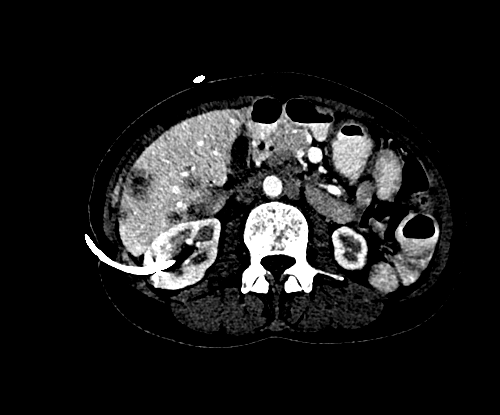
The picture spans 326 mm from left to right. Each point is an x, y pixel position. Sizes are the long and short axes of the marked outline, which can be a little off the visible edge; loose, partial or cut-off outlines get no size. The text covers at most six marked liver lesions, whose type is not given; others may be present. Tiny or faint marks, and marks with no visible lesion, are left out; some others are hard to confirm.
Abdominal CT, portal venous phase, axial slice, liver window.
- Findings: There are three marked areas on this slice; they are parts of two liver lesions. (1a) Hypoattenuating part, mainly in the right lobe, at (212, 196). It is larger on the slices above. (1b) Ovoid hypoattenuating part in the right hepatic lobe, at (140, 182). It is larger on the slices above. (2) Hypoattenuating focal lesion, 9 by 7 mm, in the right lobe, at (174, 218).
- Appearance: Part 1a measures about 90 HU against about 145 HU in the liver around it. It shows heterogeneous contrast enhancement, from about 55 to 115 HU. Its outline is notched, as when neighboring lesions touch. Its margin is well defined.
- Impression: Multiple liver lesions in the right lobe. All are hypoattenuating to the liver.